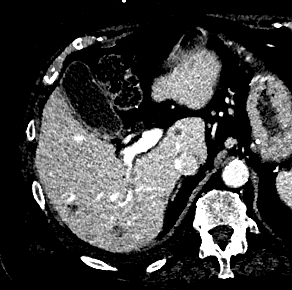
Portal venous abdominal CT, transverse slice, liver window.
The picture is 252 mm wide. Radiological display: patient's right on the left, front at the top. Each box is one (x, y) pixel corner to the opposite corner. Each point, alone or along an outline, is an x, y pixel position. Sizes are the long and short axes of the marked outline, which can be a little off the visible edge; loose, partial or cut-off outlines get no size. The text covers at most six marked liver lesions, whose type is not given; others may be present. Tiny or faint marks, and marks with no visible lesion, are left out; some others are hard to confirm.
On this image: At least three marked liver lesions are seen on this slice. (1) Round hypoattenuating lesion, 11 x 10 mm, in the right hepatic lobe, posteriorly, within (112, 225) to (124, 236). (2) Hypoattenuating lesion, 9 x 7 mm, in the right lobe, toward the back, within (68, 204) to (77, 211). (3) Hypoattenuating lesion, 6 mm, in the liver, within (175, 129) to (180, 134). At this size, lesions 2 and 3 are too small to characterize. Lesion 1's attenuation is about 70 HU; the adjacent liver is about 105 HU.
Impression: Multiple liver lesions, up to 1.1 cm here. All are hypoattenuating to the liver.